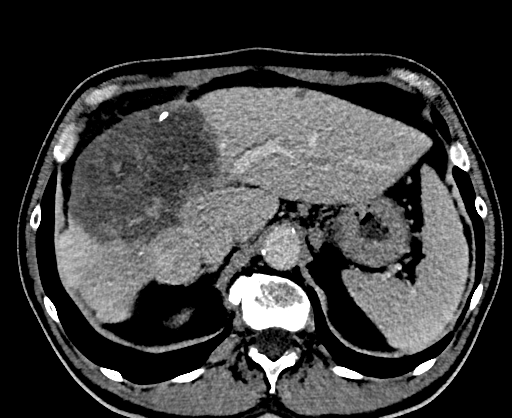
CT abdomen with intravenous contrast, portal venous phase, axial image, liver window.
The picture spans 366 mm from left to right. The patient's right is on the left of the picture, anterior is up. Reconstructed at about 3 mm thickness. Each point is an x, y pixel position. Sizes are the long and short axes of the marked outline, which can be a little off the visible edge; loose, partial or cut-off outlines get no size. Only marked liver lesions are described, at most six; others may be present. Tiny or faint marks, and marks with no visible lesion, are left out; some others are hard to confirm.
Two focal liver lesions are marked on this slice. (1) 12.0 x 8.6 cm ovoid hypoattenuating mass mainly in the right lobe, subcapsular, at (131, 184). (2) Hypoattenuating focal lesion, 0.8 x 0.6 cm, in the left liver lobe, at (300, 94). Lesion 2 is too small to characterize. Lesion 1 measures about 40 HU against about 90 HU in the liver around it. It contains markedly hyperattenuating material (over 500 HU).